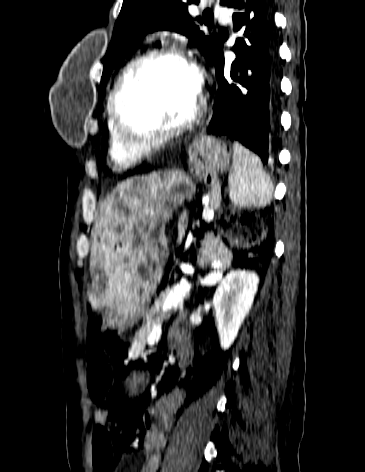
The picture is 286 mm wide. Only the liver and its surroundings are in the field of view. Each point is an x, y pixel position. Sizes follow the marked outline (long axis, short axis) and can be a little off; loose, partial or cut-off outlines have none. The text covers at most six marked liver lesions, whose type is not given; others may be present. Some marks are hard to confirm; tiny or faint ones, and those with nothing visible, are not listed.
CT abdomen, sagittal reconstruction, narrow liver window (level 80, width 150 HU).
- Findings: This plane shows at least three marked areas, which belong to at least two liver lesions. (1a) Large lobulated hypoattenuating part mostly in the left hepatic lobe, at (145, 206). (2) 24 x 18 mm oval hypoattenuating lesion in the left hepatic lobe, at (96, 279). (1b) Hypoattenuating part, 10 x 6 mm, in the left lobe, at (142, 292).
- Appearance: Part 1a's attenuation is about 80 HU; the adjacent liver is about 100 HU. Its attenuation is heterogeneous, from about 50 to 105 HU. It could be a cluster of lesions or two adjacent lesions that have merged.
- Impression: Multiple liver lesions in the left lobe. All are hypoattenuating to the liver.